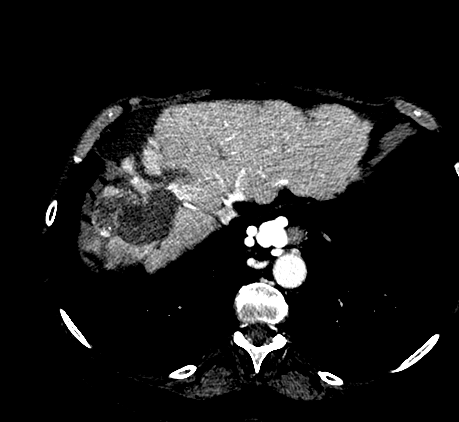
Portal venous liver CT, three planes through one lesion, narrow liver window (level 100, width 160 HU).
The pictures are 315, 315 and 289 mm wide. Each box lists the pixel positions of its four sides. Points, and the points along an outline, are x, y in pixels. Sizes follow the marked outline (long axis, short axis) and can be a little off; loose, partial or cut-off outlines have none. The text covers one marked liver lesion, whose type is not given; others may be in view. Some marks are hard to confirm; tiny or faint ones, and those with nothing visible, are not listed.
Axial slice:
A poorly enhancing, hypoattenuating lesion is seen in the right lobe; it measures about 57 x 37 mm on this slice. It measures about 55 HU against about 115 HU in the liver around it. It is well circumscribed. Position: left=96, top=189, right=177, bottom=245.
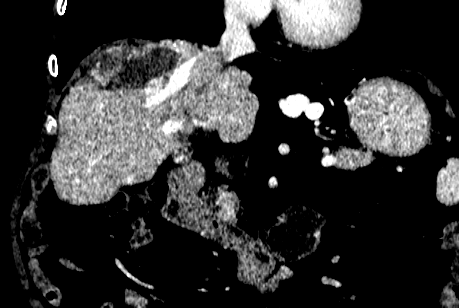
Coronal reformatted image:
57 x 28 mm. It lies within left=96, top=45, right=177, bottom=88.
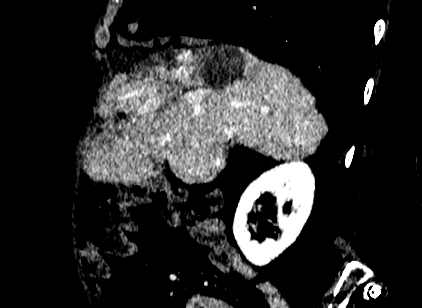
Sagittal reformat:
35 x 31 mm. Position: left=197, top=44, right=245, bottom=89.
Summary: The lesion is 5.8 x 3.9 x 3.3 cm in extent (transverse x anteroposterior x craniocaudal), about 33 mL.